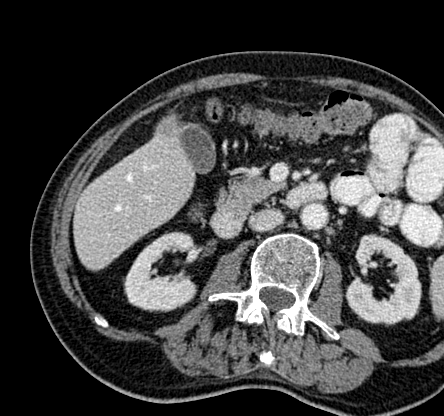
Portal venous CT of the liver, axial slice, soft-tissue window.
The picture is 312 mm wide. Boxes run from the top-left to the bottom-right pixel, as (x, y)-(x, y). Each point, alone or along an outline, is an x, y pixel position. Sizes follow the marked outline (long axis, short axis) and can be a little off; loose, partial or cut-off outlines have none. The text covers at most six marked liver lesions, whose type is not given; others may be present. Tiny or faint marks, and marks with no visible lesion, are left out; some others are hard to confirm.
- Findings: A round hypoattenuating lesion is seen in the liver. It is larger on the slices above.
- Appearance: It is hypoattenuating to the liver parenchyma by about 40 HU (75 versus 115 HU).
- Position: (168, 129).
- Impression: Round hypoattenuating lesion in the liver.